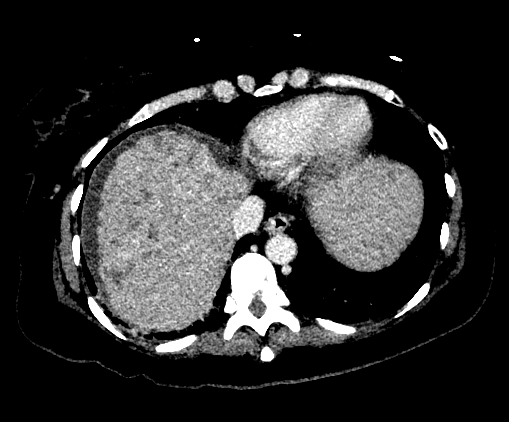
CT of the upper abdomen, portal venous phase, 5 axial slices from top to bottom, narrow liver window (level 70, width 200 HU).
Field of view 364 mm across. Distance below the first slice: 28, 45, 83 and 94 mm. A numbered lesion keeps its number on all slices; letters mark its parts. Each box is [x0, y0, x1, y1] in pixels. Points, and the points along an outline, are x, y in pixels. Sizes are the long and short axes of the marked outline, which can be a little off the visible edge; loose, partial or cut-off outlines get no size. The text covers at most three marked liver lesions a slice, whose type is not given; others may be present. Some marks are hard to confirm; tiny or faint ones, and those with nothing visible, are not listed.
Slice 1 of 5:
This slice shows at least two marked liver lesions. (1) Hypoattenuating lesion, in the right lobe, toward the back, at (115, 274). (2) Mildly hypoattenuating lesion, in the liver, at (160, 141). Lesion 1 is hypoattenuating to the liver parenchyma by about 35 HU (60 versus 95 HU).
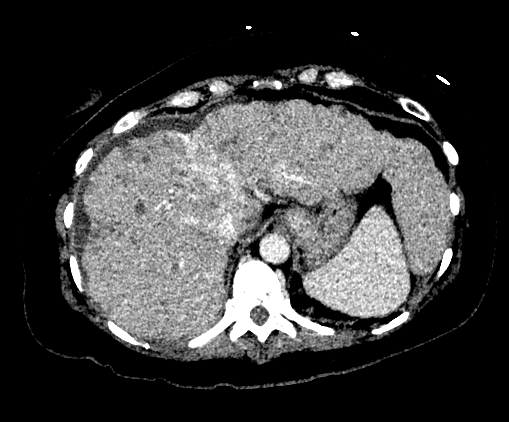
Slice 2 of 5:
This slice shows at least two marked liver lesions. (3) 7 mm hypoattenuating lesion in the right lobe, toward the front, within [141, 154, 149, 162]. (4) Hypoattenuating lesion, 7 mm, in the right lobe, within [135, 204, 143, 212]. At this size, lesion 4 is too small to characterize.
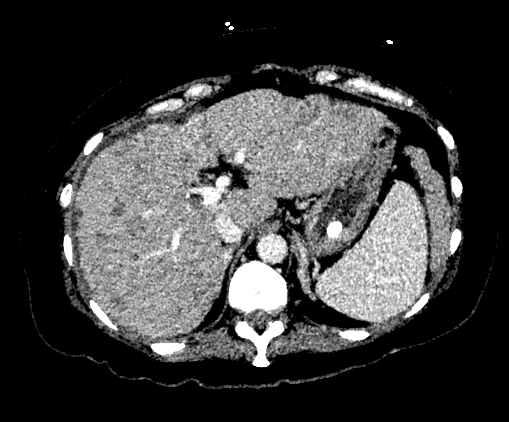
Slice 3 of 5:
Three focal liver lesions are marked on this slice. (5) Hypoattenuating lesion, 6 mm, in the right lobe, toward the back, within [112, 297, 120, 304]. (6) Hypoattenuating lesion, in the right hepatic lobe, at (116, 211). (7) 4 mm hypoattenuating focal lesion in the right lobe, within [77, 211, 81, 215]. Lesions 5 and 7 are too small to characterize.
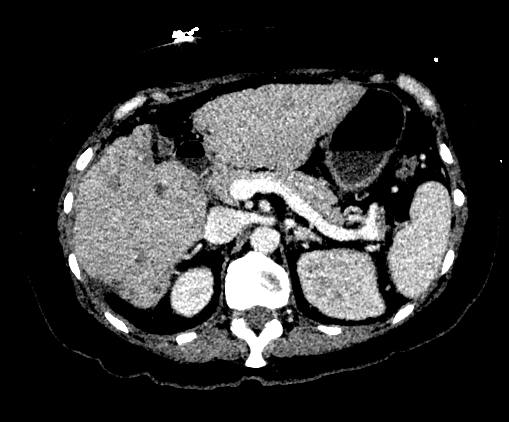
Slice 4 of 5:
This slice shows at least three marked liver lesions. (8) Hypoattenuating focal lesion, 9 mm, in the right liver lobe, within [155, 184, 165, 195]. (9) 9 x 7 mm hypoattenuating lesion in the right lobe, within [136, 254, 146, 265]. (10) Hypoattenuating lesion, in the liver, at (212, 153).
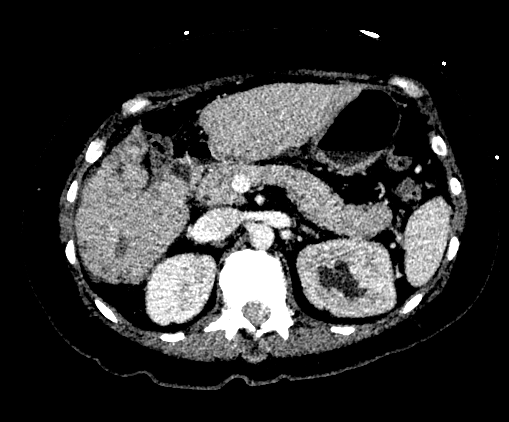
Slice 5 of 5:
At least three marked liver lesions are seen on this slice. (11) 14 x 10 mm oval hypoattenuating, poorly enhancing lesion in the right hepatic lobe, within [115, 237, 128, 256]. (12) Hypoattenuating lesion, in the right hepatic lobe, at (119, 171). (13) Hypoattenuating lesion, in the right hepatic lobe, toward the back, at (104, 270). Lesion 11's attenuation is about 45 HU; the adjacent liver is about 95 HU.
Impression: More than 15 liver lesions are marked in the scan.